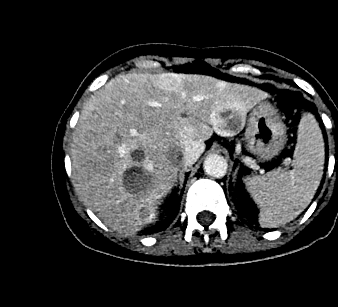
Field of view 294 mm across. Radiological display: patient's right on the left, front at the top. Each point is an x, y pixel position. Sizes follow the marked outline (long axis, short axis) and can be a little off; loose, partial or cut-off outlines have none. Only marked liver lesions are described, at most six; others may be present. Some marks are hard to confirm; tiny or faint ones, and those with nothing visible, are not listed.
CT of the liver with intravenous contrast, portal venous phase, axial image, liver window, W 200 L 80.
FINDINGS: This slice shows five marked areas, which belong to four liver lesions. (1a) Lobulated hypoattenuating, poorly enhancing part in the right hepatic lobe, 44 x 32 mm overall, at (139, 182). (2) Rounded hypoattenuating lesion, 25 x 24 mm, mainly in the left lobe, at (230, 120). (1b) Hypoattenuating part, 21 x 16 mm, in the liver, at (174, 156). (3) Hyperattenuating lesion, in the liver, at (187, 134). (4) 9 mm faintly hypoattenuating lesion in the right hepatic lobe, toward the back, at (144, 212). Part 1a measures about 50 HU against about 95 HU in the liver around it. Its outline is notched, as when neighboring lesions touch.
Impression: Multiple liver lesions in both lobes, up to 4.4 cm here.